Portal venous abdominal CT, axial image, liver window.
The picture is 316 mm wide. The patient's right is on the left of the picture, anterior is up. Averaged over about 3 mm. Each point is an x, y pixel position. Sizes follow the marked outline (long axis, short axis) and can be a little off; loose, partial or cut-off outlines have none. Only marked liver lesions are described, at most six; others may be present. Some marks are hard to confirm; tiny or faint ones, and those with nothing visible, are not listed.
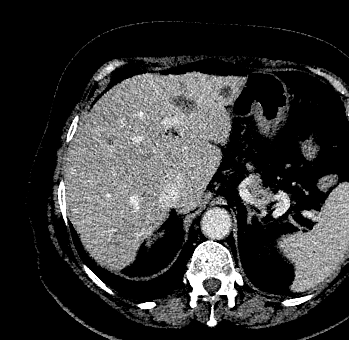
This slice shows three marked liver lesions. (1) Hypoattenuating, poorly enhancing focal lesion, in the left lobe, at (182, 101). It is larger on the slices below. (2) Round hypoattenuating lesion, 11 x 10 mm, in the left liver lobe, at (226, 91). (3) Hypoattenuating lesion, 5 mm, in the right hepatic lobe, at (110, 141). Lesion 3 is too small to characterize. Lesion 1's attenuation is about 35 HU; the adjacent liver is about 80 HU.